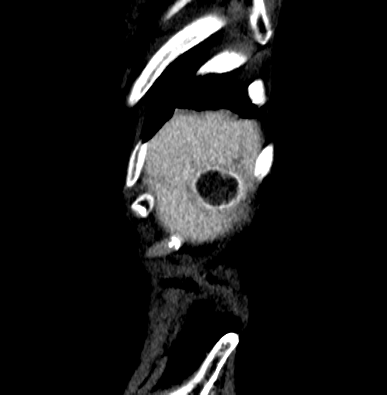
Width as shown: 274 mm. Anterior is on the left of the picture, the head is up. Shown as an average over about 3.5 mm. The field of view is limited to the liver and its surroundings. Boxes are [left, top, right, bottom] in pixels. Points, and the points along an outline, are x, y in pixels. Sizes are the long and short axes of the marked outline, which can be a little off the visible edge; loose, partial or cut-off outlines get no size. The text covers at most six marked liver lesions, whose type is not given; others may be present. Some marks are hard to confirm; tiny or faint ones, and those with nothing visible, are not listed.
Liver CT, portal venous phase, sagittal reformat, liver window.
{"findings": "This plane shows two marked liver lesions. (1) 3.0 x 2.5 cm hypoattenuating mass lesion in the right lobe, within [196, 170, 237, 204]. (2) Hypoattenuating lesion in the right lobe, at (236, 161).", "appearance": "Lesion 1's attenuation is about 35 HU; the adjacent liver is about 120 HU. It is well defined.", "impression": "Multiple liver lesions in the right lobe, up to 3.0 cm here."}